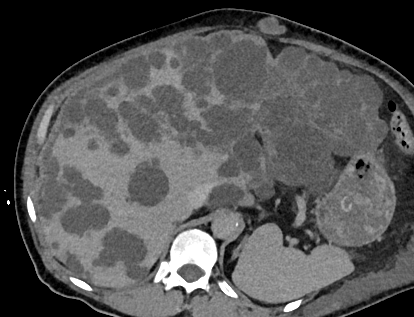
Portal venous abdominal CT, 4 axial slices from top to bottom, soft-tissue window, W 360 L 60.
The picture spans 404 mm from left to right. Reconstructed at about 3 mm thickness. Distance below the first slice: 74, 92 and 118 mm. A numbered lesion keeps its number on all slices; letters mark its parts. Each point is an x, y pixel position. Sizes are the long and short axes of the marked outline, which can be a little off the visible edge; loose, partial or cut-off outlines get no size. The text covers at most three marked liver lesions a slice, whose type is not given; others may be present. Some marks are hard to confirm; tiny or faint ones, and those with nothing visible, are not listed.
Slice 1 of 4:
There are eight marked areas on this slice; they are parts of two liver lesions. (1a) Hypoattenuating part mostly in the left hepatic lobe, 313 by 147 mm overall, at (310, 118). (1b) Hypoattenuating part in the right liver lobe, 86 by 56 mm overall, at (90, 215). (1c) Hypoattenuating part, 56 by 53 mm overall, in the right hepatic lobe, posteriorly, at (119, 246). Part 1a measures about 15 HU against about 70 HU in the liver around it. It could be a cluster of lesions or two adjacent lesions that have merged.
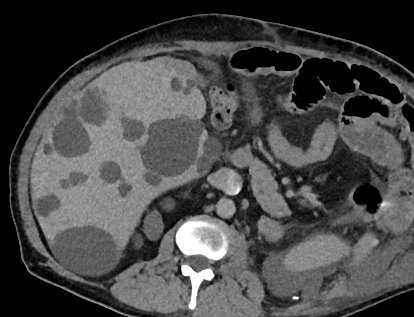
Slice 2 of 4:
There are nine marked areas on this slice; they are parts of four liver lesions. (1a) Large lobulated hypoattenuating part, in the liver, subcapsular, at (171, 148). This slice passes near its lower end. (1b) Large lobulated hypoattenuating part, in the right lobe, at (70, 139). This slice passes near its lower end. (1c) Large hypoattenuating part in the right lobe, abutting the liver capsule, at (87, 250). It is larger on the slices above. Part 1a's attenuation is about 10 HU; the adjacent liver is about 75 HU. Its outline is notched, as when neighboring lesions touch.
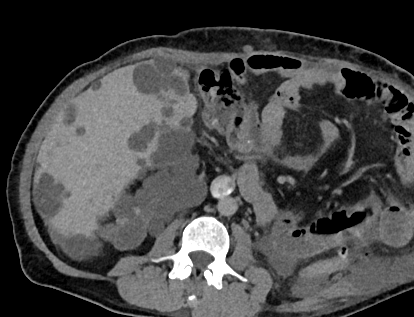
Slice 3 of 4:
There are eight marked areas on this slice; they are parts of five liver lesions. (1a) Large hypoattenuating part in the liver, at (174, 141). This slice passes near its lower end. (1b) Large hypoattenuating part, mainly in the left lobe, at (160, 79). It is larger on the slices above. (2) Lobulated hypoattenuating focal lesion in the right hepatic lobe, 41 by 34 mm overall, at (48, 196). Part 1a is hypoattenuating to the liver parenchyma by about 70 HU (10 versus 80 HU). It could be a cluster of lesions or two adjacent lesions that have merged.
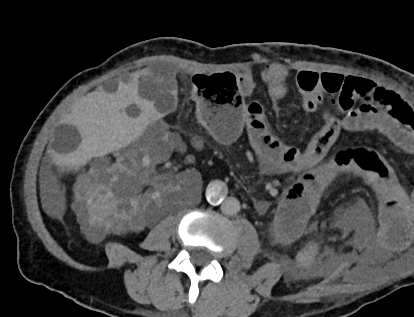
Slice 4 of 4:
This slice shows five marked areas, which belong to three liver lesions. (1a) Hypoattenuating part, mostly in the left hepatic lobe, subcapsular, at (162, 93). This slice passes near its lower end. (3) Round hypoattenuating lesion, 32 by 30 mm, in the right hepatic lobe, at (66, 138). (1b) Hypoattenuating part in the left hepatic lobe, at (164, 69). It is larger on the slices above. Part 1a's attenuation is about 15 HU; the adjacent liver is about 75 HU.
IMPRESSION: More than 15 liver lesions are marked in the scan in both lobes.